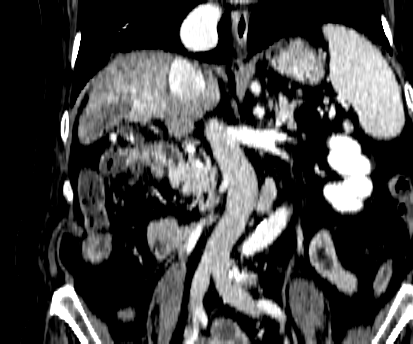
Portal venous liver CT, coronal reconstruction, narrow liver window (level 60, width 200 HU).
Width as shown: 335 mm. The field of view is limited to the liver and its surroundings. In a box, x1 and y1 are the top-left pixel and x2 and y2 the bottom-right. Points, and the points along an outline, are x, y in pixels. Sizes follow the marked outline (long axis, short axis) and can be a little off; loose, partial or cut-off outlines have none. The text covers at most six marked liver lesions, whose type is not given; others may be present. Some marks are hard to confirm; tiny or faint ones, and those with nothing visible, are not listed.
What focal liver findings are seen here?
This plane shows a poorly enhancing, hypoattenuating lesion in the right hepatic lobe.
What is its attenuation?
It measures about 45 HU against about 85 HU in the liver around it. Its outline is notched, as when neighboring lesions touch.
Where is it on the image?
Position: (123, 103).